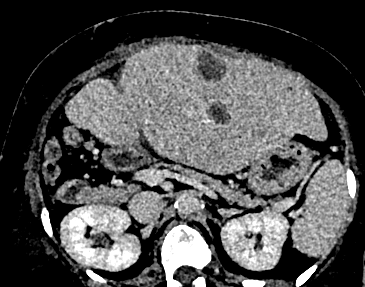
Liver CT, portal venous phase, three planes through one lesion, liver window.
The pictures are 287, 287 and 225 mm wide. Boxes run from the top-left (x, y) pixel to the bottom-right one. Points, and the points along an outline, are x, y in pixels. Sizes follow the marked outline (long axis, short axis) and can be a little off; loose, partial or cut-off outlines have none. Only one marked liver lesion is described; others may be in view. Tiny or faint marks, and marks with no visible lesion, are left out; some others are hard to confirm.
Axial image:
There is a round poorly enhancing, hypoattenuating focal lesion in the liver, measuring about 2.7 x 2.4 cm. It is hypoattenuating to the liver parenchyma by about 40 HU (40 versus 80 HU). Its edge follows 203,50 215,53 223,59 226,69 224,74 219,79 206,80 199,76 196,72 196,57 197,54.
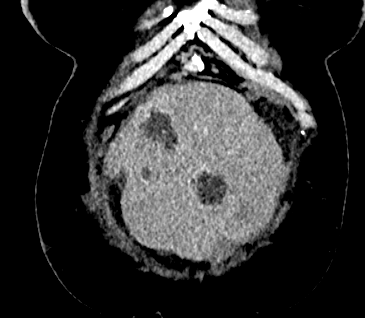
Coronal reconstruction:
2.8 x 2.6 cm. Its outline runs through 203,173 217,173 224,178 226,189 219,203 204,204 198,198 195,189 195,181 200,174.
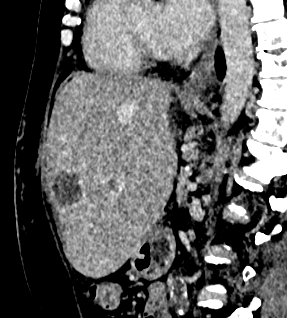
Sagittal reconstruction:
2.8 x 2.6 cm. Its outline runs through 58,173 75,174 80,187 80,195 79,198 74,202 65,205 60,205 54,202 51,195 51,182 53,177.
Conclusion: The lesion spans 26 mm transverse, 31 mm anteroposterior and 30 mm craniocaudal, volume about 9.3 mL.